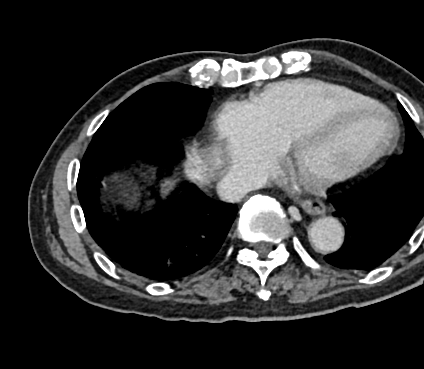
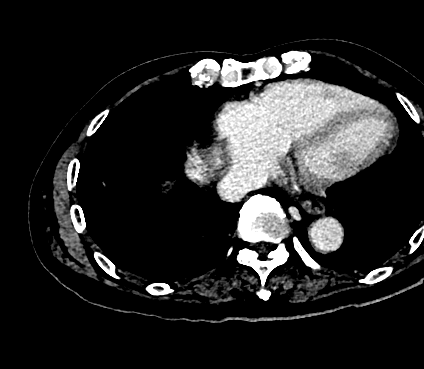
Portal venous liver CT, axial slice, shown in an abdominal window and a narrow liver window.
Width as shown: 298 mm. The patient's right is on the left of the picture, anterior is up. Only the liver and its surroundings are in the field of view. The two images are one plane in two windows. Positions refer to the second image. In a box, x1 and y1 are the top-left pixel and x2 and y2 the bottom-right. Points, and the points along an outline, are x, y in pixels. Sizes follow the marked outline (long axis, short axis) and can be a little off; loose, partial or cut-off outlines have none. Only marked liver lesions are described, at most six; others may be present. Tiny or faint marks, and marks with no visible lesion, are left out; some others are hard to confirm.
Findings: A mass is seen in the liver, abutting the liver capsule. It is larger on the slices below. It shows heterogeneous contrast enhancement, from about 45 to 130 HU. It lies at (212, 160).
Summary: Mass in the liver on this slice.